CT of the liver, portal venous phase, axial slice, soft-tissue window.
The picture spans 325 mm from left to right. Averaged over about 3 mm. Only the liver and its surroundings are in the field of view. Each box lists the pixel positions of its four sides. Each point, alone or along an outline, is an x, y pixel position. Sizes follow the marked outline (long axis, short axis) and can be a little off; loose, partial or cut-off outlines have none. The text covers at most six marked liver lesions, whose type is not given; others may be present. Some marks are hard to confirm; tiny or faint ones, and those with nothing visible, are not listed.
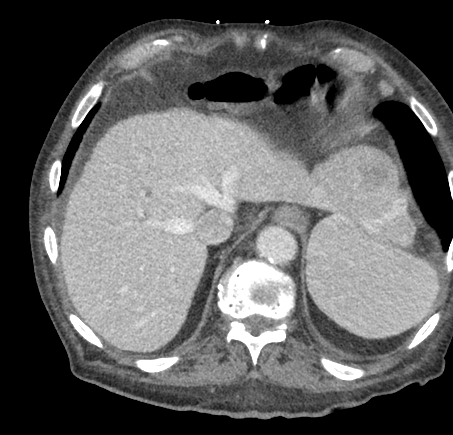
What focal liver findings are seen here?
There is a hypoattenuating mass lesion mostly in the left hepatic lobe, measuring about 5.2 x 5.0 cm.
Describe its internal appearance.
It is hypoattenuating to the liver parenchyma by about 25 HU (105 versus 130 HU).
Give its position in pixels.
Location on the image: left=325, top=148, right=395, bottom=217.